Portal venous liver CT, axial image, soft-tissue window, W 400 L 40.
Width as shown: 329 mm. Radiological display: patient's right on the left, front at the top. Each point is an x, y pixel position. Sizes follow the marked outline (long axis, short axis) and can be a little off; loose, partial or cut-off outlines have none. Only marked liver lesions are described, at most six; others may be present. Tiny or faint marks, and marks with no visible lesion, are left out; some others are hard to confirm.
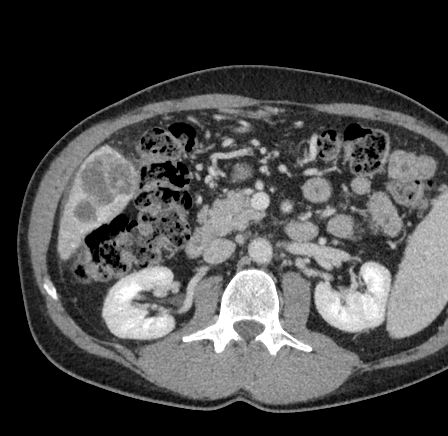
Findings: Hypoattenuating lesion in the right liver lobe. This slice passes near its lower end. It is hypoattenuating to the liver parenchyma by about 65 HU (45 versus 110 HU). It is partially enhancing, ranging from about 25 to 85 HU. Its outline is notched, as when neighboring lesions touch. It lies at (105, 177).
Summary: Hypoattenuating lesion in the right liver lobe.